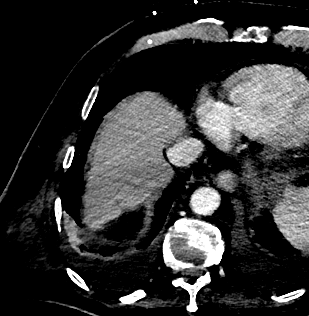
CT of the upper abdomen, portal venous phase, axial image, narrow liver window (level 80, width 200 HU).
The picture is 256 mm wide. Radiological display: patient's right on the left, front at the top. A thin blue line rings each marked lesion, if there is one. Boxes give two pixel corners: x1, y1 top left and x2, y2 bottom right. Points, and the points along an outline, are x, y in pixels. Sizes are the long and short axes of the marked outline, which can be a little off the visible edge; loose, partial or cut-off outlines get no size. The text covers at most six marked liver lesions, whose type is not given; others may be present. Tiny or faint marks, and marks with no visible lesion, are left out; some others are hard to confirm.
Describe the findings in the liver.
No marked lesion here.